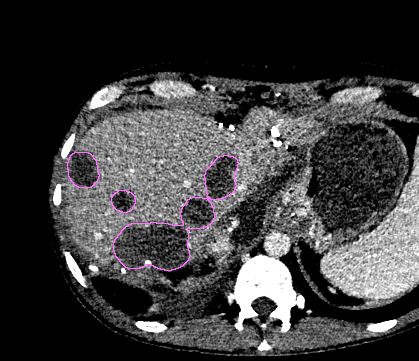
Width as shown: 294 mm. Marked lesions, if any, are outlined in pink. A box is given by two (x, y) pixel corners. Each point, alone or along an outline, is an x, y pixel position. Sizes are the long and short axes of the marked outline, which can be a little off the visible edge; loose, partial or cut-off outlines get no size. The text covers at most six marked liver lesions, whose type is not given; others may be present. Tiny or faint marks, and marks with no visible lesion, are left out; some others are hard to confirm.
CT of the liver with intravenous contrast, portal venous phase, axial slice, liver window, W 180 L 90.
On this image: This slice shows four marked areas, which belong to three liver lesions. (1a) Hypoattenuating part, 76 by 37 mm overall, in the right lobe, at (165, 246). (1b) 33 by 23 mm hypoattenuating part in the liver, at (220, 182). (2) Hypoattenuating lesion, 26 by 21 mm, in the right liver lobe, at (82, 167). (3) 16 by 14 mm round hypoattenuating lesion in the right liver lobe, at (124, 201). Part 1a is hypoattenuating to the liver parenchyma by about 50 HU (40 versus 90 HU). Its outline is notched, as when neighboring lesions touch. It contains markedly hyperattenuating material (over 500 HU) at (147, 262).
IMPRESSION: Multiple liver lesions, up to 7.6 cm here. All are hypoattenuating to the liver.